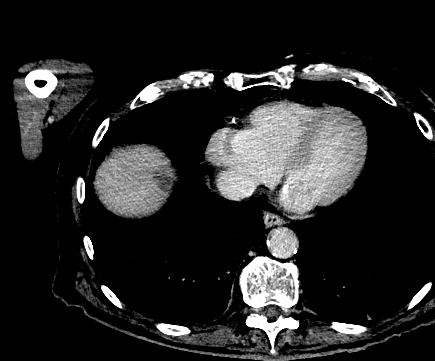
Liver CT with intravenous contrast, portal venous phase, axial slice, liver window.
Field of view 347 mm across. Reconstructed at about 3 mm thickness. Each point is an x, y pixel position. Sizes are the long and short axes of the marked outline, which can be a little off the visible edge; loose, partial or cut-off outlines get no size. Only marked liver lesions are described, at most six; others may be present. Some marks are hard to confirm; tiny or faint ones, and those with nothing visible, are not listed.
On this image: This slice shows a hypoattenuating, poorly enhancing lesion in the right liver lobe, about 17 x 13 mm. Its attenuation is about 40 HU; the adjacent liver is about 75 HU.
IMPRESSION: Hypoattenuating, poorly enhancing lesion in the right liver lobe, up to 1.7 cm here.